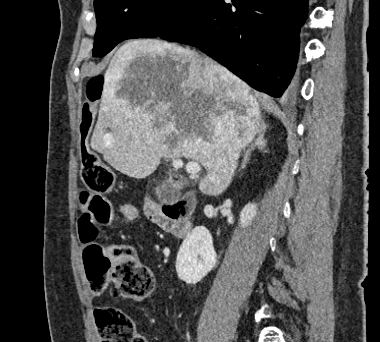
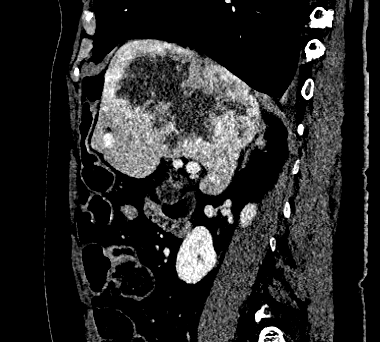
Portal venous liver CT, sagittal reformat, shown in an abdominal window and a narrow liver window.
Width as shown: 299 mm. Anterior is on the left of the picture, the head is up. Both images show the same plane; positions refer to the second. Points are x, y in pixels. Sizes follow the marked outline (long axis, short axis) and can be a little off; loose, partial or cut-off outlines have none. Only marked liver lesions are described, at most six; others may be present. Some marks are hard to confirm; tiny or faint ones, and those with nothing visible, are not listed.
Description: Large lobulated hypoattenuating lesion in the liver, subcapsular. It measures about 60 HU against about 115 HU in the liver around it. It is partially enhancing, ranging from about 20 to 140 HU. It may consist of adjoining lesions. It lies at (164, 86).
Summary: Large lobulated hypoattenuating lesion in the liver on this plane.